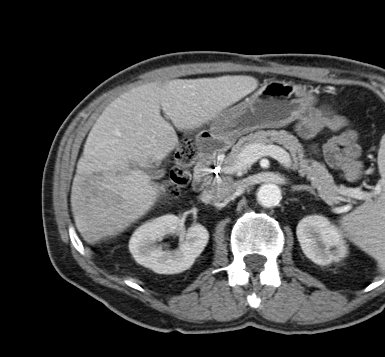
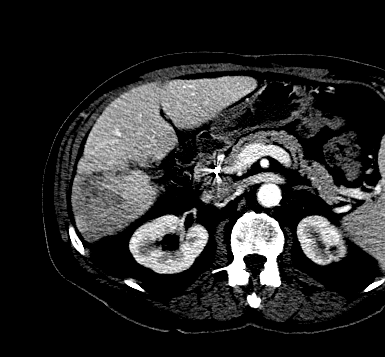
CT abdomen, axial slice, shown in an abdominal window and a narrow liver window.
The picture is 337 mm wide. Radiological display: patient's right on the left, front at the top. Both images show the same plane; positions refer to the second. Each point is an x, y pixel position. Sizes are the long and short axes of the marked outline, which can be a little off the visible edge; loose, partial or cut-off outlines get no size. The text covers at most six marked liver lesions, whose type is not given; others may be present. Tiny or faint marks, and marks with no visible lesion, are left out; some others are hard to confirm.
This slice shows a hypoattenuating lesion in the right liver lobe. It is larger on the slices above. It measures about 80 HU against about 100 HU in the liver around it. Its outline is notched, as when neighboring lesions touch. Position: (90, 185).